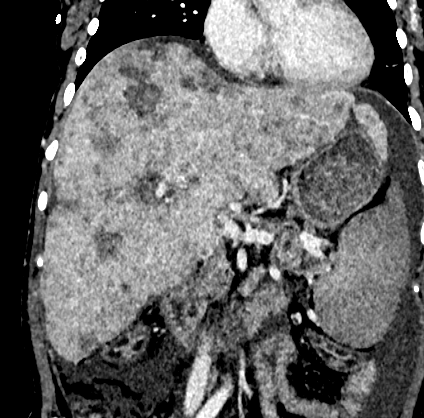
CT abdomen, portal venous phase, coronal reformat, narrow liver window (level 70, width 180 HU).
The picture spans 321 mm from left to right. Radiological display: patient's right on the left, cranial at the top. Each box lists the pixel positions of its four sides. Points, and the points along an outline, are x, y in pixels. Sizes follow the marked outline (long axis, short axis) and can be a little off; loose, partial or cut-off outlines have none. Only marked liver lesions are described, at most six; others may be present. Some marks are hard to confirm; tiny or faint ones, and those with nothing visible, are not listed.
On this image: This plane shows at least 11 marked areas, which belong to at least four liver lesions. (1a) Large hypoattenuating part, mainly in the right lobe, at (140, 64). (1b) Poorly enhancing, hypoattenuating part, 28 x 23 mm, in the right liver lobe, within left=93, top=226, right=122, bottom=259. (1c) Lobulated hypoattenuating, poorly enhancing part in the right lobe, at (142, 191). (1d) 22 x 18 mm hypoattenuating part in the right lobe, within left=94, top=128, right=122, bottom=152. (2) 18 x 14 mm hypoattenuating, poorly enhancing lesion in the right liver lobe, within left=76, top=333, right=98, bottom=351. (1e) Hypoattenuating part, in the left hepatic lobe, at (335, 109). Part 1a measures about 65 HU against about 95 HU in the liver around it. It enhances only in part, measuring from about 30 to 95 HU. It may consist of adjoining lesions.
Conclusion: Multiple liver lesions in both lobes. All are hypoattenuating to the liver.